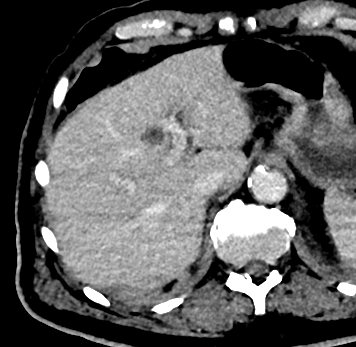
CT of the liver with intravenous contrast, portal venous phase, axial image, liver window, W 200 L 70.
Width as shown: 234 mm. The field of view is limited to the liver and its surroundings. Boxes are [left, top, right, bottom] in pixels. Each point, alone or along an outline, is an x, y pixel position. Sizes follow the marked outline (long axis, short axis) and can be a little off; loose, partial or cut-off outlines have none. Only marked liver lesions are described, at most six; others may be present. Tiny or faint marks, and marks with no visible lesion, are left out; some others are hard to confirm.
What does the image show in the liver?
A hypoattenuating, poorly enhancing lesion is seen in the right lobe; it measures about 15 x 12 mm on this slice.
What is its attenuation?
Its attenuation is about 40 HU; the adjacent liver is about 100 HU.
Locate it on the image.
Its bounding box is [142, 127, 164, 145].